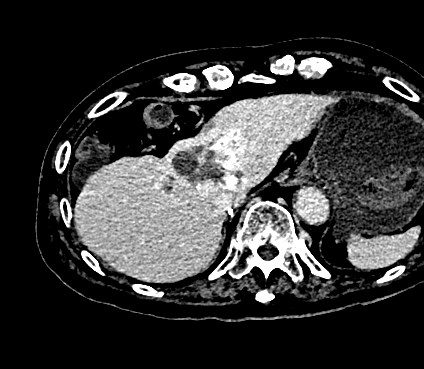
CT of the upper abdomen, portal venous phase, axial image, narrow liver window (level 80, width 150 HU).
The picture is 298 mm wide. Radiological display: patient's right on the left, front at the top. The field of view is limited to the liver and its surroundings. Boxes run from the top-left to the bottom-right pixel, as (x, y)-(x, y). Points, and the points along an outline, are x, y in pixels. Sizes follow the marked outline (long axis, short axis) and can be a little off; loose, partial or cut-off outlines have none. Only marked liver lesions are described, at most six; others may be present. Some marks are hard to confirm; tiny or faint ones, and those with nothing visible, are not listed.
Heterogeneous lesion in the liver. Location on the image: (221, 156).